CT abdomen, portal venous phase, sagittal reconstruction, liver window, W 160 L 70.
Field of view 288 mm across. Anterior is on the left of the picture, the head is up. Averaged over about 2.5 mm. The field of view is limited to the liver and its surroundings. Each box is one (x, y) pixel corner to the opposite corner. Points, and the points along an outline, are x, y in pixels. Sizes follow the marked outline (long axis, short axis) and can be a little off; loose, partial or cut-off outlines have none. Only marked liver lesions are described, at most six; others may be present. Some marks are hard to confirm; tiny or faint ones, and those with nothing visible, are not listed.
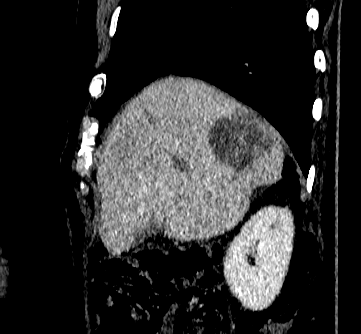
Description: This plane shows a round hypoattenuating, poorly enhancing lesion in the right liver lobe, posteriorly, about 51 x 50 mm. It measures about 40 HU against about 85 HU in the liver around it. Its bounding box is (209, 109) to (272, 171).
Summary: Round hypoattenuating, poorly enhancing lesion, 5.1 cm, in the right liver lobe.